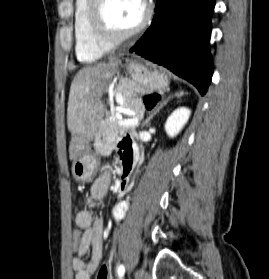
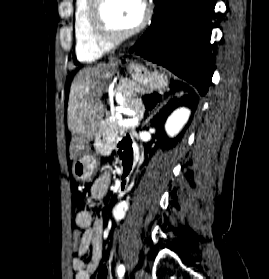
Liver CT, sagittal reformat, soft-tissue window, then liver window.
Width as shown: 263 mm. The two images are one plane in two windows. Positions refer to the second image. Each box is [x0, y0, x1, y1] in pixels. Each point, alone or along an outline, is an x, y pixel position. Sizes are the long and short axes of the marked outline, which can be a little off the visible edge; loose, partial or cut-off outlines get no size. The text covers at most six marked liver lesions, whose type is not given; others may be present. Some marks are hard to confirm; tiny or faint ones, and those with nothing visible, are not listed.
Description: This plane shows a mildly hypoattenuating focal lesion in the left hepatic lobe. Position: (76, 135).
Conclusion: Mildly hypoattenuating focal lesion in the left hepatic lobe on this plane.